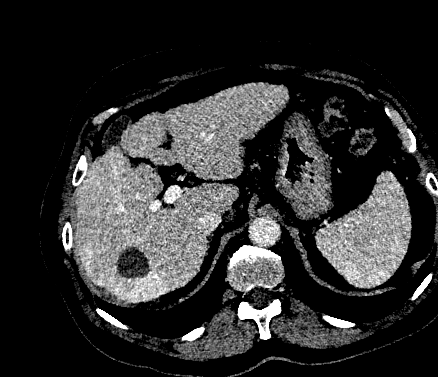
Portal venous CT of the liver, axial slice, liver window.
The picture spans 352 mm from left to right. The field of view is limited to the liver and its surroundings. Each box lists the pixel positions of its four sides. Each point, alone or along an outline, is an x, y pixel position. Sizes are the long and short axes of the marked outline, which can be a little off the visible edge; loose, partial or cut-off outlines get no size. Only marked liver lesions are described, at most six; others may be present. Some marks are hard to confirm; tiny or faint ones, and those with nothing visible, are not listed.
{"findings": "This slice shows a hypoattenuating lesion in the right lobe, toward the back, about 2.7 x 2.5 cm.", "appearance": "It is hypoattenuating to the liver parenchyma by about 90 HU (25 versus 115 HU). It is well circumscribed.", "position": "(128, 248) (136, 248) (147, 257) (149, 268) (146, 274) (142, 276) (128, 278) (121, 275) (118, 272) (117, 264) (119, 256) (124, 250).", "impression": "Hypoattenuating lesion in the right lobe, 2.7 cm on this slice."}